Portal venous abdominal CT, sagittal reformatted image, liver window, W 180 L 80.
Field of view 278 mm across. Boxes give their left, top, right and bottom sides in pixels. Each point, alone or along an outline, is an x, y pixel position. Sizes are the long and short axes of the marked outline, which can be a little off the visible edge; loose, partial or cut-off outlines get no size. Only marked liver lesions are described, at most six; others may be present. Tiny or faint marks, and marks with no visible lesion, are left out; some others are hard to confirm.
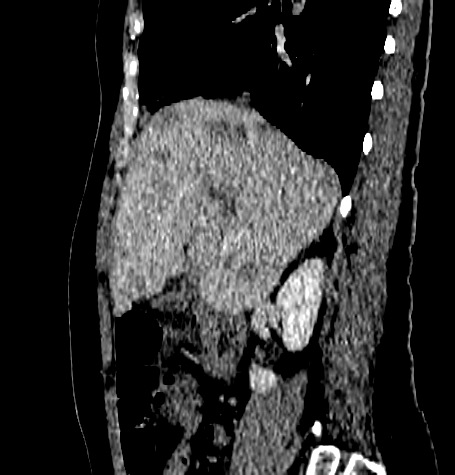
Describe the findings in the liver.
This plane shows six marked areas, which belong to three liver lesions. (1a) Oval hypoattenuating part in the liver, at (230, 134). Only its margin lies in this plane. (1b) Hypoattenuating, poorly enhancing part in the liver, at (227, 200). Only its margin lies in this plane. (2) Round hypoattenuating focal lesion, 12 by 10 mm, in the right lobe, outline (240, 266) (253, 266) (254, 278) (252, 281) (244, 281) (243, 278) (240, 278). (3) Hypoattenuating lesion in the right liver lobe, abutting the liver capsule, at (327, 181). (1c) Hypoattenuating part in the liver, at (160, 155). Only its margin lies in this plane. (1d) Hypoattenuating part, in the liver, at (167, 116). Only its margin lies in this plane.
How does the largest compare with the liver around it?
Part 1a measures about 65 HU against about 90 HU in the liver around it.